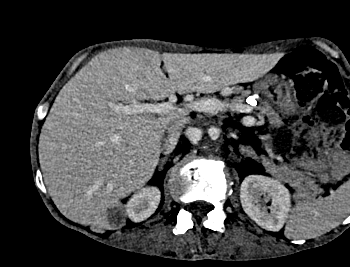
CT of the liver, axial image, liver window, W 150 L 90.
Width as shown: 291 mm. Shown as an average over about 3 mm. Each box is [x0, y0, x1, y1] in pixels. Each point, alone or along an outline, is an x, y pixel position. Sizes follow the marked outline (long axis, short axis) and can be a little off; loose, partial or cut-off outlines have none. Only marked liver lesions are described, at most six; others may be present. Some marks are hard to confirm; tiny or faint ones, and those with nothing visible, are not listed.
FINDINGS: There is a hypoattenuating focal lesion in the right hepatic lobe, toward the back, measuring about 17 by 16 mm. Its attenuation is about 55 HU; the adjacent liver is about 95 HU. Its edge follows 111,207 120,208 124,212 124,219 122,223 118,226 111,225 107,219 107,210.
Conclusion: Hypoattenuating focal lesion in the right hepatic lobe, up to 1.7 cm here.